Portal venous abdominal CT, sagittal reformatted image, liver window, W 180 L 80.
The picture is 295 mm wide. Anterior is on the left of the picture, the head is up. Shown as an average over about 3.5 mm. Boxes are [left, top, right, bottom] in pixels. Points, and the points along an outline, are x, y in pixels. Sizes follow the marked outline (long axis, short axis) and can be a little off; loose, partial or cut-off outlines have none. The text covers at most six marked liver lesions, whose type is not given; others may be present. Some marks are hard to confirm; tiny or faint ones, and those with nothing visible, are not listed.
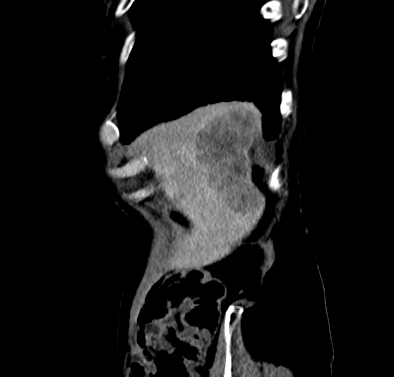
Description: There is a large hypoattenuating mass in the right lobe, subcapsular. It measures about 65 HU against about 90 HU in the liver around it. It could be a cluster of lesions or two adjacent lesions that have merged. Location on the image: (218, 145).
IMPRESSION: Large hypoattenuating mass in the right lobe.